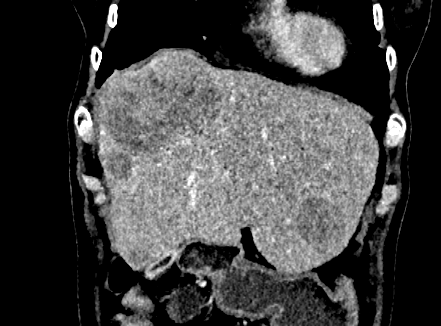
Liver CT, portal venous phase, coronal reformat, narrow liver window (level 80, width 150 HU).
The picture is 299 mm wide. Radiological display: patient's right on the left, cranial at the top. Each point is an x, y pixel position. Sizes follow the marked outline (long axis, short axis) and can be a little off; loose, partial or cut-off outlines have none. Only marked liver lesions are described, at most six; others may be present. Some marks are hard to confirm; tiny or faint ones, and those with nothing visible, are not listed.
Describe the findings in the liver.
This plane shows three marked liver lesions. (1) Large lobulated hypoattenuating lesion in the liver, at (143, 120). (2) Round faintly hypoattenuating mass, 3.7 x 3.2 cm, in the left lobe, at (318, 220). (3) Faintly hypoattenuating focal lesion, in the liver, at (137, 256).
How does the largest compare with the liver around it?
Lesion 1 is hypoattenuating to the liver parenchyma by about 20 HU (75 versus 95 HU). Its outline is notched, as when neighboring lesions touch.